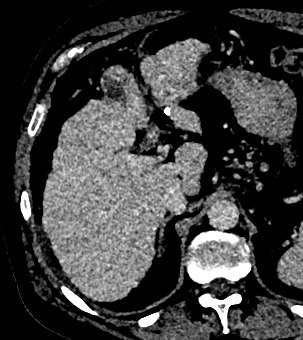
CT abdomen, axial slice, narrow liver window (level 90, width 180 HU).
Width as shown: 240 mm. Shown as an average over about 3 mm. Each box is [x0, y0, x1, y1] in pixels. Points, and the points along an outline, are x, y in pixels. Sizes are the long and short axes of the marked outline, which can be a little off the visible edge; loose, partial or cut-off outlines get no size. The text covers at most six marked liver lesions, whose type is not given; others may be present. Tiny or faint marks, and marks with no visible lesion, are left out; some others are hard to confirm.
On this image: This slice shows an oval hypoattenuating mass lesion in the liver, abutting the liver capsule, about 3.1 x 2.1 cm. It is hypoattenuating to the liver parenchyma by about 45 HU (55 versus 100 HU). It is heterogeneous, ranging from about 20 to 105 HU. It lies within [104, 66, 129, 104].
IMPRESSION: Oval hypoattenuating mass lesion in the liver, 3.1 cm on this slice.